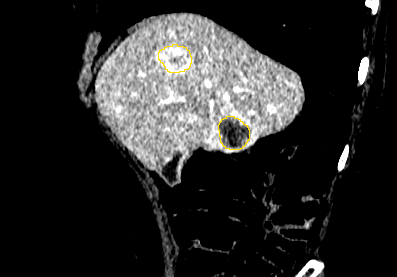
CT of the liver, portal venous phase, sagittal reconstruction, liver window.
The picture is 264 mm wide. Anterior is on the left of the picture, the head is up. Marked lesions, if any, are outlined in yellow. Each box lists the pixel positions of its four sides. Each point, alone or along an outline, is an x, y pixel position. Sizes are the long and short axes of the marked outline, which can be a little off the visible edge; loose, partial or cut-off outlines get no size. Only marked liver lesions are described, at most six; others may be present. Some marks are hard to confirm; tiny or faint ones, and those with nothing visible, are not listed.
- Findings: Two marked liver lesions are seen on this plane. (1) Hypoattenuating focal lesion, 22 x 20 mm, in the right liver lobe, at (234, 135). (2) 22 x 18 mm hyperattenuating focal lesion in the right hepatic lobe, at (176, 59).
- Appearance: Lesion 1 measures about 50 HU against about 130 HU in the liver around it. It enhances only in part, measuring from about 20 to 80 HU.
- Impression: Multiple liver lesions in the right lobe, up to 2.2 cm here.